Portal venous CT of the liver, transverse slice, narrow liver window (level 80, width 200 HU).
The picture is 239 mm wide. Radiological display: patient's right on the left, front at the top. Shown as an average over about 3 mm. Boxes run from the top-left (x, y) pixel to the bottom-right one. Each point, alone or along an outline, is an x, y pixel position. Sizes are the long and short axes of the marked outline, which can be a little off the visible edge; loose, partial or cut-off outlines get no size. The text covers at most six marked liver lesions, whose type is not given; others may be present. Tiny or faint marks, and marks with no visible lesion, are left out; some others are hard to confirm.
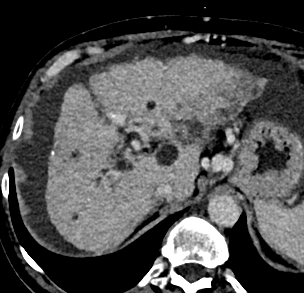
Findings: This slice shows at least four marked liver lesions. (1) Large hypoattenuating lesion mainly in the left lobe, at (193, 129). (2) Hypoattenuating lesion, 0.8 cm, in the liver, within (146, 101) to (155, 109). (3) Hypoattenuating lesion in the left hepatic lobe, at (254, 90). (4) 0.4 cm hypoattenuating lesion in the right hepatic lobe, toward the back, within (73, 214) to (77, 219). At this size, lesions 2 and 4 are too small to characterize. Lesion 1 is hypoattenuating to the liver parenchyma by about 45 HU (45 versus 90 HU). It enhances only in part, measuring from about 5 to 75 HU. It may consist of adjoining lesions.
Conclusion: Multiple liver lesions in both lobes. All are hypoattenuating to the liver.